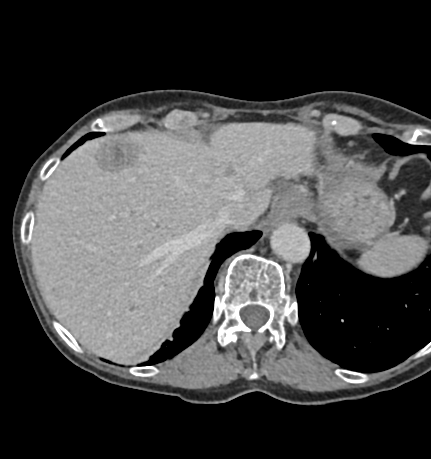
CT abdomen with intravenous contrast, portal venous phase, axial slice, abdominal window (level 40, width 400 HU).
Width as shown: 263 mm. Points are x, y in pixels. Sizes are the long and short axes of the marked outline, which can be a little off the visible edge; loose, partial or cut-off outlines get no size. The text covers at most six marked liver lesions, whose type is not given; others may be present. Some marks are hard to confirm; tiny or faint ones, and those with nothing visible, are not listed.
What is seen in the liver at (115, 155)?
Oval hypoattenuating, poorly enhancing focal lesion in the right liver lobe, about 29 x 20 mm. It is hypoattenuating to the liver parenchyma by about 45 HU (60 versus 105 HU).
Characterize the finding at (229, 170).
Hypoattenuating focal lesion in the liver, about 6 mm. It is too small to characterize.